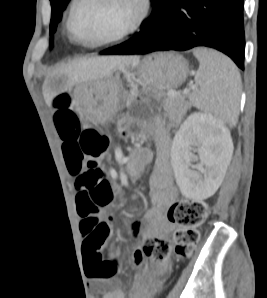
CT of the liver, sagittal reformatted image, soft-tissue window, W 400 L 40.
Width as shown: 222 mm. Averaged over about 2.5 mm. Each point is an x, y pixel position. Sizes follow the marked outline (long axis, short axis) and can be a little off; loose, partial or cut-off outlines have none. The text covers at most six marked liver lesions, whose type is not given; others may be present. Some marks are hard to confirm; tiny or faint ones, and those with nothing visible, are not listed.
{"findings": "A hypoattenuating lesion is seen in the left hepatic lobe; it measures about 20 x 16 mm on this plane.", "appearance": "It measures about 50 HU against about 90 HU in the liver around it.", "impression": "Hypoattenuating lesion in the left hepatic lobe, 2.0 cm on this plane."}